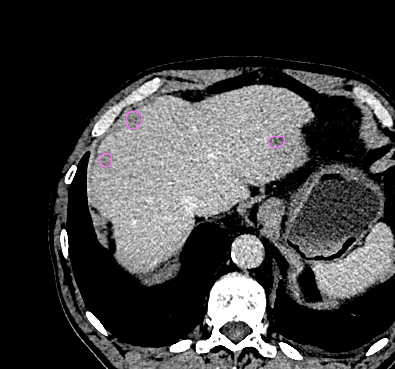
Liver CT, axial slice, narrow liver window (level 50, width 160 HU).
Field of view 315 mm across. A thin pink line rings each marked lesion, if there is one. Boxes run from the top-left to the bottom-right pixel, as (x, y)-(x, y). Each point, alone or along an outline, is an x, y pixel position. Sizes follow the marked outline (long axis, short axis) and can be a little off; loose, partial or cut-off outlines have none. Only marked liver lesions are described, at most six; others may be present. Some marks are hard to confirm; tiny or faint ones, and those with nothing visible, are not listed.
FINDINGS: This slice shows three marked liver lesions. (1) 13 by 12 mm hypoattenuating lesion in the liver, at (133, 119). (2) 12 by 8 mm hypoattenuating lesion in the left liver lobe, at (275, 141). (3) 10 by 9 mm slightly hypoattenuating lesion in the right hepatic lobe, at (105, 160). Lesion 1 measures about 55 HU against about 75 HU in the liver around it.
Conclusion: Three liver lesions in both lobes, the largest 1.3 cm on this slice. All are hypoattenuating to the liver.